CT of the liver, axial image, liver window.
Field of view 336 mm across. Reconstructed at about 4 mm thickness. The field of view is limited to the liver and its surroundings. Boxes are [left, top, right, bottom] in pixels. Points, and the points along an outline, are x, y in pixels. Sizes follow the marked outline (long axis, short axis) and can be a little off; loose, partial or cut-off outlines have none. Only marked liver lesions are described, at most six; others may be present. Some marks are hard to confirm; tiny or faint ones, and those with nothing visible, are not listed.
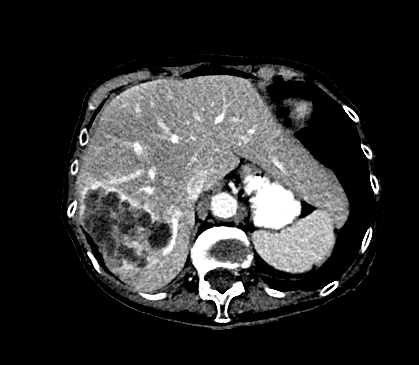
- Findings: Hypoattenuating lesion in the right liver lobe, about 77 by 54 mm.
- Appearance: It is hypoattenuating to the liver parenchyma by about 70 HU (65 versus 135 HU). Its attenuation is heterogeneous, from about 35 to 130 HU. Its margin is well defined.
- Position: It lies within [83, 189, 171, 270].
- Impression: Hypoattenuating lesion in the right liver lobe, up to 7.7 cm here.